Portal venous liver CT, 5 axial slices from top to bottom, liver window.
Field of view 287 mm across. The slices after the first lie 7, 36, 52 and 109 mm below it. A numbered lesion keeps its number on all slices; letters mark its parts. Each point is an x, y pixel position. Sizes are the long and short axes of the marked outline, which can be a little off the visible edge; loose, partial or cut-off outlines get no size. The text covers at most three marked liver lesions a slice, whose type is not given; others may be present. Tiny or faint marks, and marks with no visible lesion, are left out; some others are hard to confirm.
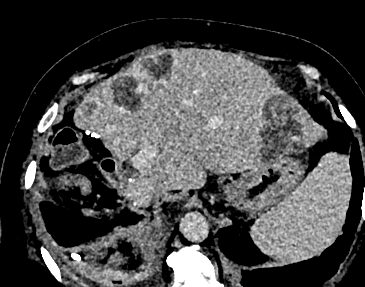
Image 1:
Four focal liver lesions are marked on this slice. (1) 56 by 36 mm hypoattenuating, poorly enhancing mass in the liver, at (281, 138). (2) 30 by 24 mm poorly enhancing, hypoattenuating lesion in the liver, at (126, 92). (3) 24 by 19 mm poorly enhancing, hypoattenuating lesion in the liver, at (160, 66). Lesion 1 measures about 50 HU against about 80 HU in the liver around it.
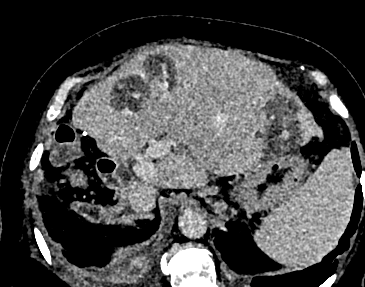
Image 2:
This slice shows at least three marked liver lesions. (1) Hypoattenuating, poorly enhancing lesion, 55 by 36 mm, in the liver, at (281, 138). (2) 34 by 30 mm poorly enhancing, hypoattenuating lesion in the liver, at (129, 93). (3) 30 by 23 mm oval hypoattenuating mass in the liver, at (160, 66). Lesion 1 is hypoattenuating to the liver parenchyma by about 30 HU (50 versus 80 HU).
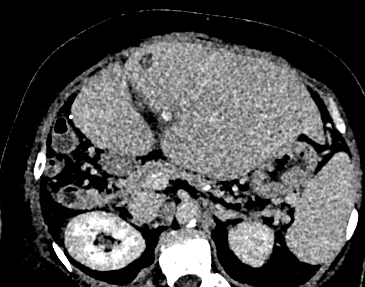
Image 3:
(4) A hypoattenuating, poorly enhancing lesion is seen in the liver; it measures about 12 by 10 mm on this slice. It measures about 50 HU against about 85 HU in the liver around it. Location on the image: (146, 61).
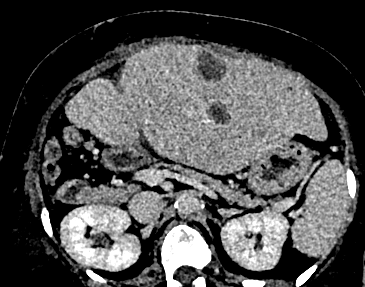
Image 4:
At least two marked liver lesions are seen on this slice. (5) 27 by 24 mm round poorly enhancing, hypoattenuating lesion in the liver, at (209, 66). (6) Hypoattenuating, poorly enhancing focal lesion, 19 by 15 mm, in the liver, at (217, 111). Lesion 5 is hypoattenuating to the liver parenchyma by about 40 HU (40 versus 80 HU).
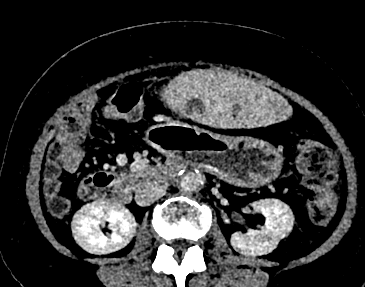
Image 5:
This slice shows two marked liver lesions. (7) 15 by 13 mm rounded poorly enhancing, hypoattenuating lesion in the liver, at (195, 106). (8) Hypoattenuating lesion, 8 by 6 mm, in the liver, at (236, 108). Lesion 7's attenuation is about 45 HU; the adjacent liver is about 85 HU.
Impression: The scan holds more than 15 marked liver lesions. The largest is 5.4 x 6.3 x 5.3 cm in extent (transverse x anteroposterior x craniocaudal), about 51 mL.